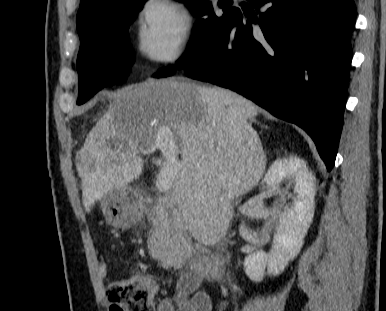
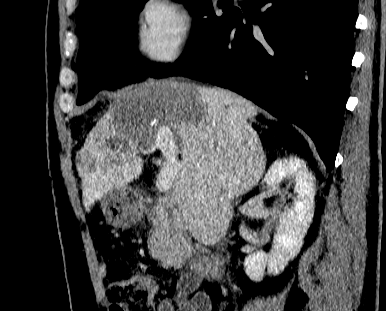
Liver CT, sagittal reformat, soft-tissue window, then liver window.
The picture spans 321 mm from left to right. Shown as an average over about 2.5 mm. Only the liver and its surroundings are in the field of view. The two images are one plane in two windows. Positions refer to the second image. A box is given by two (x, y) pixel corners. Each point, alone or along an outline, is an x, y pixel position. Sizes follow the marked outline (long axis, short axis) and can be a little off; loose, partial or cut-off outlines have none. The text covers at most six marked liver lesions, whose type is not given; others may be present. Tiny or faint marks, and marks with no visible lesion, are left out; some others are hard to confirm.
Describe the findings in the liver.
One marked liver lesion appears as two separate parts on this plane. (1a) Lobulated hypoattenuating part, 96 by 48 mm overall, in the liver, outline (162, 81) (193, 85) (204, 103) (204, 117) (196, 123) (132, 128) (157, 130) (157, 140) (151, 141) (150, 147) (131, 147) (119, 164) (110, 164) (106, 141) (117, 134) (113, 122) (114, 109) (120, 104) (117, 97) (137, 93) (138, 88). (1b) Hypoattenuating part, in the liver, at (86, 160).
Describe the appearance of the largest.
Part 1a measures about 45 HU against about 85 HU in the liver around it. Its outline is notched, as when neighboring lesions touch.